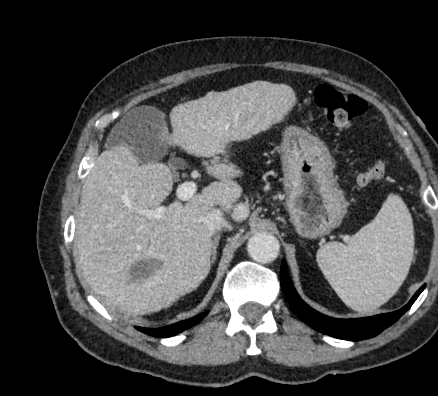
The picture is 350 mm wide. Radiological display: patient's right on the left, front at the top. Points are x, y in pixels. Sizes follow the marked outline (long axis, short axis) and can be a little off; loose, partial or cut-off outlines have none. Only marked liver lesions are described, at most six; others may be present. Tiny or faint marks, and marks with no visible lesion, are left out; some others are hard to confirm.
Abdominal CT, portal venous phase, transverse slice, soft-tissue window, W 400 L 40.
FINDINGS: An oval poorly enhancing, hypoattenuating focal lesion is seen in the right liver lobe, toward the back; it measures about 29 x 17 mm on this slice. It is hypoattenuating to the liver parenchyma by about 70 HU (35 versus 105 HU).
Conclusion: Oval poorly enhancing, hypoattenuating focal lesion, 2.9 cm, in the right liver lobe.